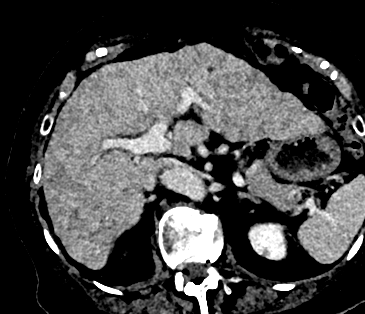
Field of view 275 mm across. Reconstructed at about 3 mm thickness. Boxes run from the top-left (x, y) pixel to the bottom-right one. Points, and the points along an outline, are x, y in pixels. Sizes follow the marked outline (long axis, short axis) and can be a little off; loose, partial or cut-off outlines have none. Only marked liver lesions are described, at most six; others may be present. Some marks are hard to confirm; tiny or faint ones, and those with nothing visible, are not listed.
Portal venous liver CT, axial slice, narrow liver window (level 80, width 160 HU).
- Findings: There is a hypoattenuating lesion in the left lobe, measuring about 0.3 cm. At this size it is too small to characterize.
- Position: Its edge follows 210,67 212,68 212,70 209,70.
- Impression: Hypoattenuating lesion, 3 mm, in the left lobe.